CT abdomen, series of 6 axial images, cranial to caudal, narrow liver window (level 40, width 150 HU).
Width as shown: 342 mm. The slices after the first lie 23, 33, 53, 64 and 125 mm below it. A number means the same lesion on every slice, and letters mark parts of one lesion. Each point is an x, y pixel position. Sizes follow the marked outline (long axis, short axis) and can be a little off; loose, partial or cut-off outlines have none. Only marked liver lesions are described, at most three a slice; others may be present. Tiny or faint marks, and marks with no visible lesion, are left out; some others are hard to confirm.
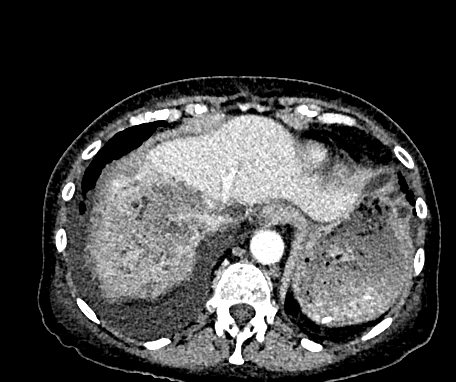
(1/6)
At least two marked liver lesions are seen on this slice. (1) Large faintly hypoattenuating mass mostly in the right hepatic lobe, at (163, 224). (2) Hypoattenuating focal lesion in the right liver lobe, at (124, 252). Lesion 1 measures about 50 HU against about 65 HU in the liver around it.
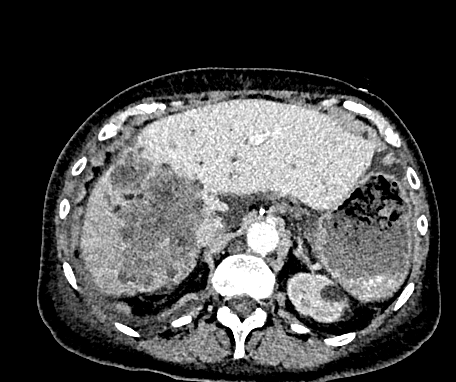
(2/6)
(1) A hypoattenuating lesion is seen mostly in the right hepatic lobe; it measures about 10.5 x 6.4 cm on this slice. Its attenuation is about 40 HU; the adjacent liver is about 70 HU.
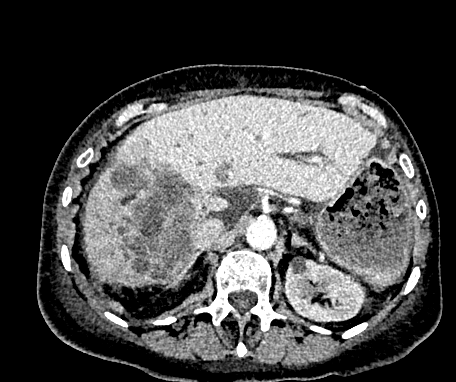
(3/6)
This slice shows two marked liver lesions. (1) Hypoattenuating lesion, 9.6 x 6.1 cm, mostly in the right hepatic lobe, at (157, 234). (3) Hypoattenuating lesion in the left liver lobe, at (222, 176). Lesion 1 measures about 40 HU against about 70 HU in the liver around it.
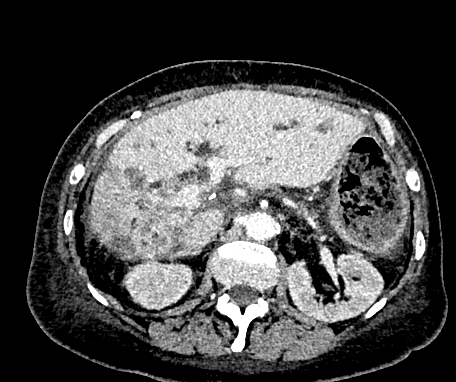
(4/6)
This slice shows three marked areas, which belong to two liver lesions. (1a) Heterogeneous part in the right lobe, at (163, 235). This slice passes near its lower end. (1b) Ovoid hypoattenuating part in the right liver lobe, at (136, 179). This slice passes near its lower end. (4) Hypoattenuating focal lesion, 1.3 x 0.9 cm, in the left lobe, at (326, 125). Part 1a's outline is notched, as when neighboring lesions touch.
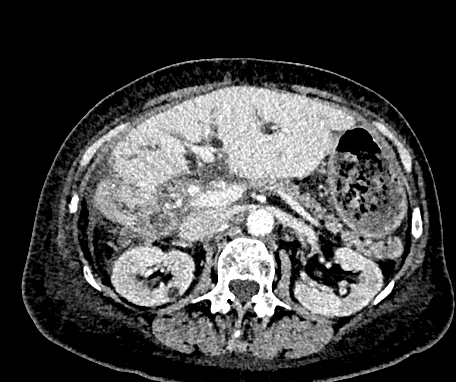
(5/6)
Two marked liver lesions are seen on this slice. (1) Hypoattenuating focal lesion, in the right lobe, at (159, 220). This slice passes near its lower end. (5) Hypoattenuating focal lesion in the right hepatic lobe, at (122, 207). Lesion 1 measures about 35 HU against about 55 HU in the liver around it. Its outline is notched, as when neighboring lesions touch.
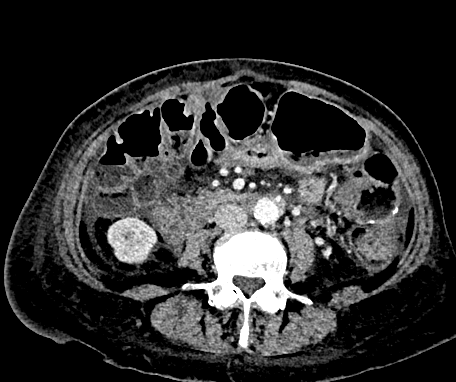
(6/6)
No liver lesion is outlined on this slice.
Summary: The scan holds five marked liver lesions in both lobes.